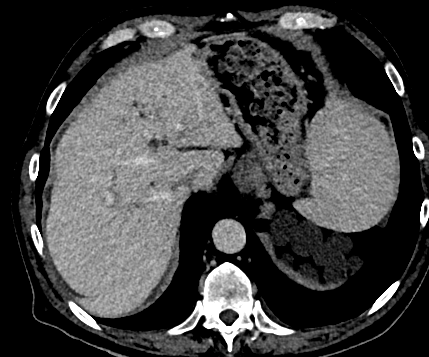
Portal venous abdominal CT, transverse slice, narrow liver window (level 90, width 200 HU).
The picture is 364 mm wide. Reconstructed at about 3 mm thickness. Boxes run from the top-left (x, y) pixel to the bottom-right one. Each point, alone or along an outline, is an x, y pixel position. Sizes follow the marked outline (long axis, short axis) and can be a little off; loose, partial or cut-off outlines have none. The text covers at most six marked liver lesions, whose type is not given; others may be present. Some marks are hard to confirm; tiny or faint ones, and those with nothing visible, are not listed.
Five focal liver lesions are marked on this slice. (1) Hypoattenuating lesion, 17 x 10 mm, in the liver, within (148, 139) to (168, 150). (2) Hypoattenuating lesion in the left hepatic lobe, at (194, 55). (3) 6 mm hypoattenuating lesion in the liver, within (140, 112) to (145, 118). (4) 5 mm hypoattenuating lesion in the liver, within (133, 101) to (137, 106). (5) 4 mm hypoattenuating focal lesion in the liver, within (150, 182) to (154, 186). At this size, lesions 3, 4 and 5 are too small to characterize. Lesion 1's attenuation is about 35 HU; the adjacent liver is about 100 HU. It is well defined.